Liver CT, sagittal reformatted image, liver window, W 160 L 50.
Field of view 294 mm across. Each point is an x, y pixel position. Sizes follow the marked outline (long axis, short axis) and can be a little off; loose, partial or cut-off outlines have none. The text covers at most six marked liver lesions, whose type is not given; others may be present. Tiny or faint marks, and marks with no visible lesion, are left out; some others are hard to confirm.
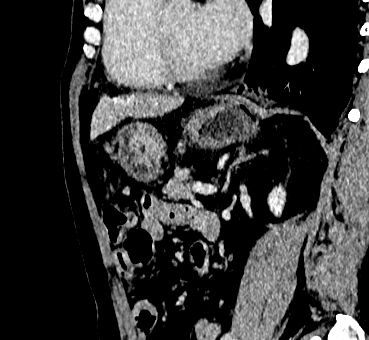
FINDINGS: Lesion in the left hepatic lobe, subcapsular. It lies at (125, 98).
Impression: Lesion in the left hepatic lobe on this plane.